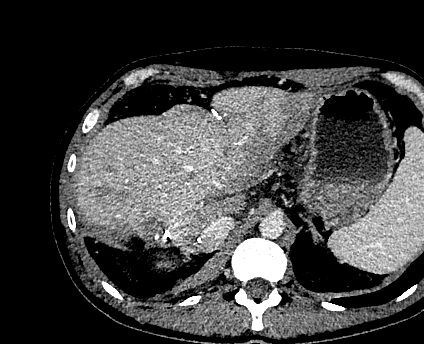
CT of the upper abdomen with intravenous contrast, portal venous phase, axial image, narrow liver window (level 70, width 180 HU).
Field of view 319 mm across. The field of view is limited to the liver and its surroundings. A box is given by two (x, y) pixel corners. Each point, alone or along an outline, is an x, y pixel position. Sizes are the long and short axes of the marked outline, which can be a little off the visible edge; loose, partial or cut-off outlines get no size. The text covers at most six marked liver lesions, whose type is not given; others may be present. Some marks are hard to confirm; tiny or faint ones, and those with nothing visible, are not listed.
{"findings": "This slice shows at least two marked areas that join into one lesion outside it. (1a) Faintly hypoattenuating part, in the right liver lobe, at (102, 194). This slice passes near its lower end. (1b) Hypoattenuating part, in the right liver lobe, toward the back, at (149, 226). This slice passes near its lower end.", "appearance": "Part 1a's attenuation is about 75 HU; the adjacent liver is about 90 HU."}